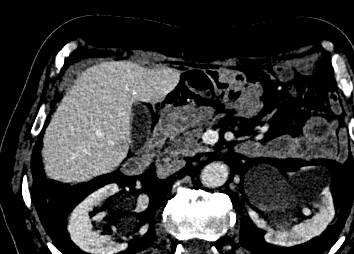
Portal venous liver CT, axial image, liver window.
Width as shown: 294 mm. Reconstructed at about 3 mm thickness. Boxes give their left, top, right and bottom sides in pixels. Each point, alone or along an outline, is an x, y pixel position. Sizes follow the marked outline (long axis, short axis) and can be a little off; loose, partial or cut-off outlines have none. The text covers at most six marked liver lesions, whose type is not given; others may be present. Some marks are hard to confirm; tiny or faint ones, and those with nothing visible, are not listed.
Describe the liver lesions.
There is a hypoattenuating focal lesion in the right liver lobe. This slice passes near its lower end.
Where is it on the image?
Location on the image: (122, 144).